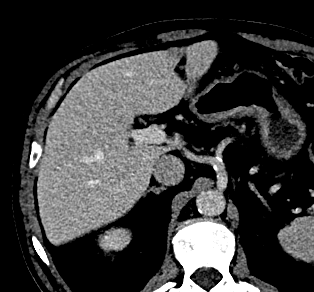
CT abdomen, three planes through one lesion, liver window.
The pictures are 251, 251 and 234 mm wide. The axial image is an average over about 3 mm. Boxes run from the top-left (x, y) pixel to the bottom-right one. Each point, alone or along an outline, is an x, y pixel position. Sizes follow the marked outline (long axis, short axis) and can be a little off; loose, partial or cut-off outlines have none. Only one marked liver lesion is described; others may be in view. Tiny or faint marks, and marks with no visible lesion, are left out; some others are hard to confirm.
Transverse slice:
There is a hypoattenuating lesion in the left liver lobe, subcapsular, measuring about 12 x 10 mm. It is hypoattenuating to the liver parenchyma by about 25 HU (65 versus 90 HU). Position: (168, 49) to (181, 60).
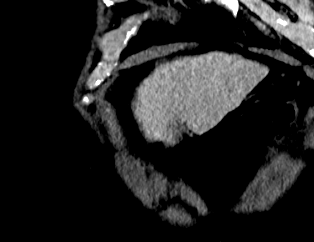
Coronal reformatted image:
Position: (177, 126).
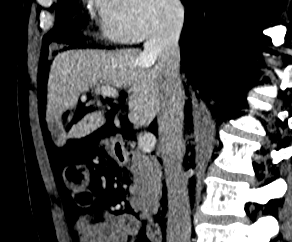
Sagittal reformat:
14 x 10 mm. Location on the image: (48, 122) to (61, 138).
IMPRESSION: Hypoattenuating lesion in the left liver lobe.